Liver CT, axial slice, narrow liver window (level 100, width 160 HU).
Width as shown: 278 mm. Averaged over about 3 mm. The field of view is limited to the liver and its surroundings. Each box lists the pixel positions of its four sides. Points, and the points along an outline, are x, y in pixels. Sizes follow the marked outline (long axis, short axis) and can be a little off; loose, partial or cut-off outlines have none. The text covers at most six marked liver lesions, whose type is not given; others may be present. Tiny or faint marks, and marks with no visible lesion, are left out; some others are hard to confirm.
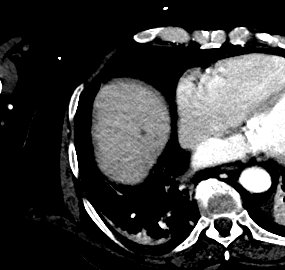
This slice shows a hypoattenuating lesion in the right lobe, about 0.6 cm. It is too small to characterize. Its outline runs through (141, 130) (145, 131) (145, 134) (142, 135) (140, 133).